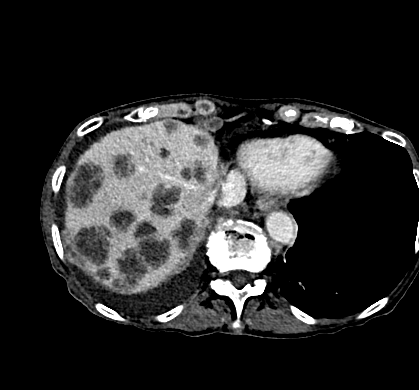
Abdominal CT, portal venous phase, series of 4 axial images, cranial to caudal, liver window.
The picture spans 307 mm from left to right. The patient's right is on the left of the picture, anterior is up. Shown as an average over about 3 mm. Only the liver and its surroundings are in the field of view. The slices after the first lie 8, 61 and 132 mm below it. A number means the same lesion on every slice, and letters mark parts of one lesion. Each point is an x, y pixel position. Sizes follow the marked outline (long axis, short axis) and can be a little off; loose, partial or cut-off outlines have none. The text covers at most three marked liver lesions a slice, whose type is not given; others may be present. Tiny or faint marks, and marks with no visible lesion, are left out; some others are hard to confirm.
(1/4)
There are eight marked areas on this slice; they are parts of four liver lesions. (1a) Large poorly enhancing, hypoattenuating part, in the right lobe, at (90, 246). (1b) Ovoid poorly enhancing, hypoattenuating part, 3.6 x 2.4 cm, in the right lobe, at (85, 183). (1c) 2.6 x 2.1 cm hypoattenuating, poorly enhancing part in the right liver lobe, at (164, 199). Part 1a's attenuation is about 45 HU; the adjacent liver is about 100 HU. It may consist of adjoining lesions.
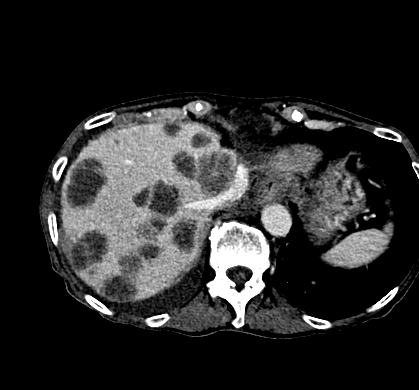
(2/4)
There are seven marked areas on this slice; they are parts of three liver lesions. (1a) Hypoattenuating part in the right hepatic lobe, 9.6 x 3.2 cm overall, at (163, 201). (2a) Poorly enhancing, hypoattenuating part, 4.7 x 3.5 cm, in the liver, at (213, 172). (1b) Hypoattenuating, poorly enhancing part, 3.9 x 2.7 cm, in the right liver lobe, at (87, 178). Part 1a measures about 45 HU against about 100 HU in the liver around it. It enhances only in part, measuring from about 25 to 80 HU.
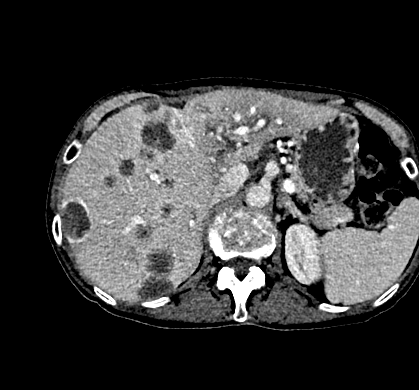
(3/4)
There are eight marked areas on this slice; they are parts of five liver lesions. (1a) Lobulated poorly enhancing, hypoattenuating part, in the right hepatic lobe, toward the back, at (159, 263). This slice passes near its lower end. (3a) Lobulated hypoattenuating, poorly enhancing part, 3.6 x 2.6 cm overall, in the liver, at (156, 135). (1b) Hypoattenuating part, in the right liver lobe, at (76, 214). It is larger on the slices above. Part 1a is hypoattenuating to the liver parenchyma by about 55 HU (45 versus 100 HU). Its outline is notched, as when neighboring lesions touch.
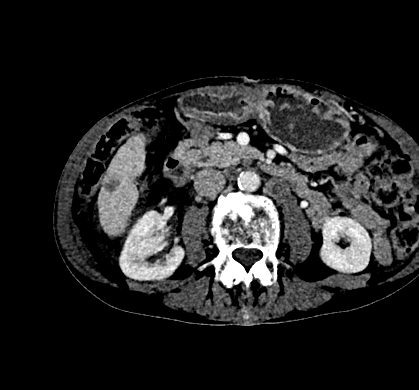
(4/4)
(4) Poorly enhancing, hypoattenuating lesion in the right lobe, about 1.1 x 0.9 cm. It is hypoattenuating to the liver parenchyma by about 45 HU (55 versus 100 HU). It lies at (112, 184).
IMPRESSION: More than 15 liver lesions are marked in the scan.